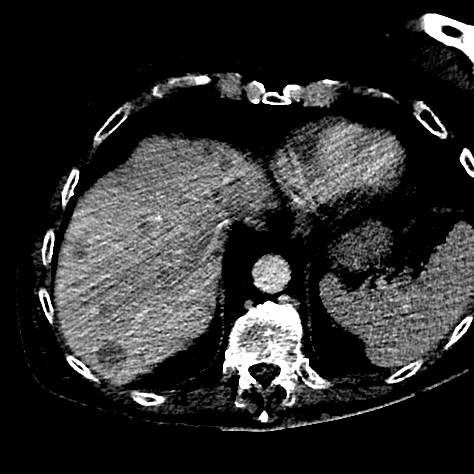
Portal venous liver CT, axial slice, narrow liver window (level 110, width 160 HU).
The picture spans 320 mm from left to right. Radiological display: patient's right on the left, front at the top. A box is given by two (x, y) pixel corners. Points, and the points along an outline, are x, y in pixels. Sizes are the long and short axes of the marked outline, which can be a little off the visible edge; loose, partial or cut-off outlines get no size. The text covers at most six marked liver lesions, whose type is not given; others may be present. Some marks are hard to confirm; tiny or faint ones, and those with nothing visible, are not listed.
- Findings: At least two marked liver lesions are seen on this slice. (1) Rounded hypoattenuating lesion, 21 x 20 mm, in the right hepatic lobe, toward the back, within (97, 341)-(125, 371). (2) Rounded hypoattenuating lesion in the right liver lobe, at (78, 248). It is larger on the slices below.
- Appearance: Lesion 1 measures about 80 HU against about 115 HU in the liver around it.
- Impression: Multiple liver lesions in the right lobe, up to 2.1 cm here.